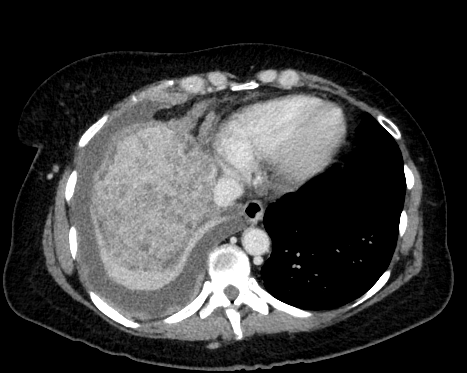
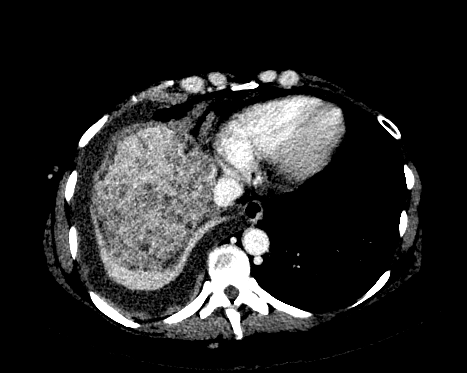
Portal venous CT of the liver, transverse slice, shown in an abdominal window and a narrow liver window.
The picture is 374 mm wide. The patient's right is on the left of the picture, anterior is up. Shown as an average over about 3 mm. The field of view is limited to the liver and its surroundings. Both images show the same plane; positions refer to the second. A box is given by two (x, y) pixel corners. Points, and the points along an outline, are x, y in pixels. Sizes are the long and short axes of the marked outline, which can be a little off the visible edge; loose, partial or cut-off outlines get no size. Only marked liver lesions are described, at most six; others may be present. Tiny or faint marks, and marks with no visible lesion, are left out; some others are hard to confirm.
- Findings: This slice shows at least two marked areas that join into one lesion outside it. (1a) Large faintly hypoattenuating part, mainly in the right lobe, at (182, 195). (1b) Hypoattenuating part in the right hepatic lobe, at (123, 191).
- Appearance: Part 1a is hypoattenuating to the liver parenchyma by about 15 HU (95 versus 110 HU). It could be a cluster of lesions or two adjacent lesions that have merged.